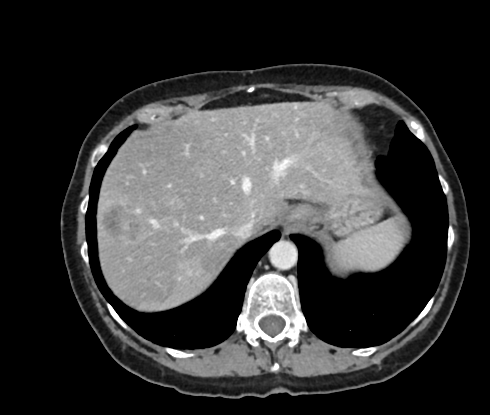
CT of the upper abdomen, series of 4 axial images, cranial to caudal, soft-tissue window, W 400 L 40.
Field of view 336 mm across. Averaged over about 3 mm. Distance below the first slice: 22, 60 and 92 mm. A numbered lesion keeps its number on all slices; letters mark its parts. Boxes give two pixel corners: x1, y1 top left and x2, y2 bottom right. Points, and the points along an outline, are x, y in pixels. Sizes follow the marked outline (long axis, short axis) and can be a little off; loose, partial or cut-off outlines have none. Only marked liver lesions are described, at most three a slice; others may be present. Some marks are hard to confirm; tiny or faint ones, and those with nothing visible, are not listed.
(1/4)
(1) There is a hypoattenuating focal lesion in the right liver lobe, measuring about 28 by 21 mm. It measures about 65 HU against about 95 HU in the liver around it. It is heterogeneous, ranging from about 40 to 105 HU. It lies within x1=101 y1=207 x2=138 y2=238.
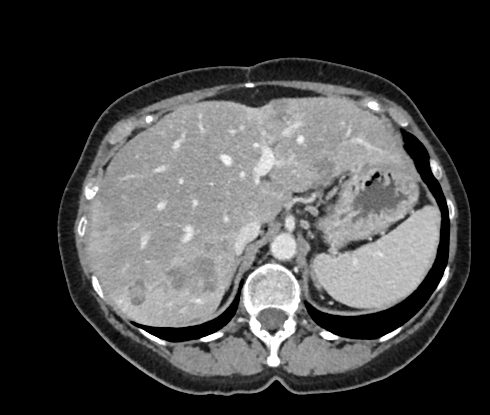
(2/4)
Four focal liver lesions are marked on this slice. (2) Hypoattenuating mass, 50 by 28 mm overall, mostly in the right hepatic lobe, outline 221,240 226,240 228,242 228,248 226,250 220,251 213,250 208,253 214,262 217,276 217,284 214,290 193,292 188,289 176,289 168,282 166,271 169,267 181,263 199,253 201,251 200,246 203,243 216,243. (3) Hypoattenuating focal lesion, in the left hepatic lobe, subcapsular, at (279, 115). (4) Oval hypoattenuating lesion, 17 by 10 mm, in the right lobe, toward the back, within x1=131 y1=281 x2=144 y2=305. Lesion 2 is hypoattenuating to the liver parenchyma by about 30 HU (75 versus 105 HU). Its outline is notched, as when neighboring lesions touch.
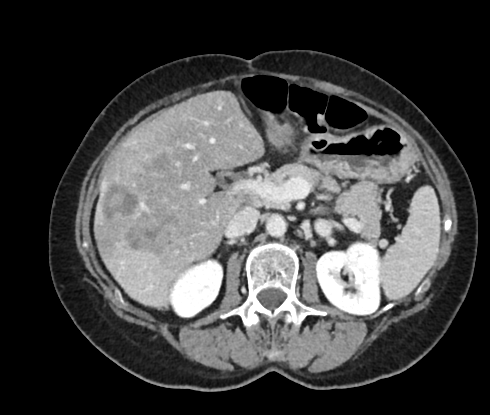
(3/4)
This slice shows three marked areas, which belong to two liver lesions. (5a) Oval slightly hypoattenuating part, 42 by 31 mm, in the right hepatic lobe, within x1=125 y1=205 x2=183 y2=253. (5b) 26 by 22 mm rounded hypoattenuating part in the right hepatic lobe, within x1=101 y1=184 x2=138 y2=218. (6) Hypoattenuating focal lesion in the right liver lobe, at (159, 163). This slice passes near its upper end. Part 5a measures about 85 HU against about 100 HU in the liver around it.
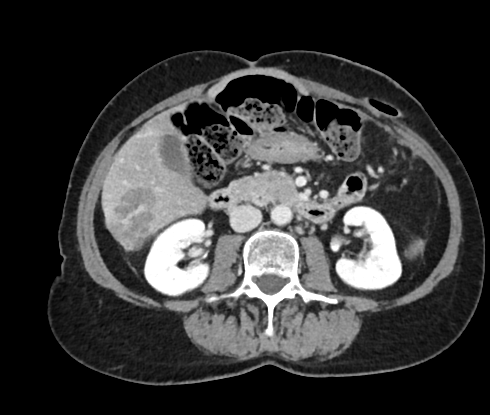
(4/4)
(5) An oval hypoattenuating mass lesion is seen in the right lobe; it measures about 43 by 28 mm on this slice. It measures about 80 HU against about 110 HU in the liver around it. Its attenuation is heterogeneous, from about 60 to 125 HU. Location on the image: x1=109 y1=188 x2=155 y2=248.
Conclusion: These slices show seven marked liver lesions in both lobes. The largest has a longest axial diameter of 59 mm over all slices, spans 66 mm from top to bottom and holds about 56 mL.